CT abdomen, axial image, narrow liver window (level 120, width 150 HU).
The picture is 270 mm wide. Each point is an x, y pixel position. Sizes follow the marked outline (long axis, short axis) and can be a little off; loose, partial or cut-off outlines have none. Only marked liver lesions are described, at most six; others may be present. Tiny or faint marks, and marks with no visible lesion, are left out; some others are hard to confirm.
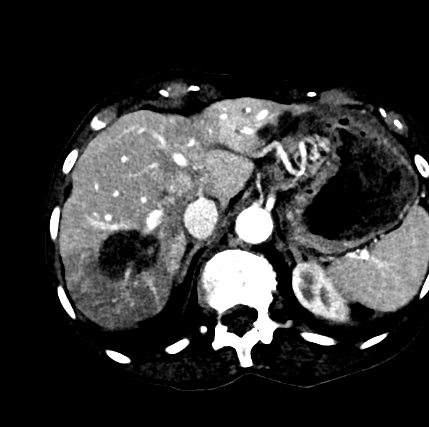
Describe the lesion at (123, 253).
Oval hypoattenuating lesion in the right lobe, about 4.2 x 2.9 cm. Its attenuation is about 50 HU; the adjacent liver is about 120 HU. It is well defined.
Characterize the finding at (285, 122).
Hypoattenuating focal lesion in the left liver lobe, about 2.6 x 1.3 cm. It measures about 55 HU against about 130 HU in the liver around it. It is well circumscribed.